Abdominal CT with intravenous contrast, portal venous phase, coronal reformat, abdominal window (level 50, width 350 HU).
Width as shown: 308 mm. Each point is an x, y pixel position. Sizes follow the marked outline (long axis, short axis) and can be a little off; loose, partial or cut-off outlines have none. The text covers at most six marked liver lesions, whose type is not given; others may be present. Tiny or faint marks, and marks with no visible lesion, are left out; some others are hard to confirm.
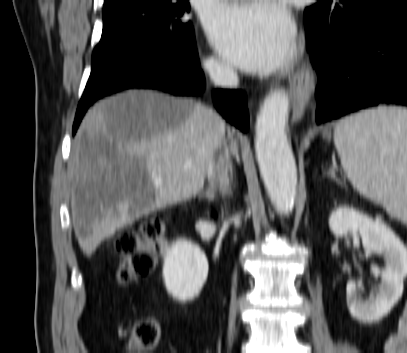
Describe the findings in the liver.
There is a large lobulated hypoattenuating lesion in the right hepatic lobe, abutting the liver capsule.
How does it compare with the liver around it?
Its attenuation is about 30 HU; the adjacent liver is about 85 HU. It may consist of adjoining lesions.
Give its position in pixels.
It lies at (107, 180).